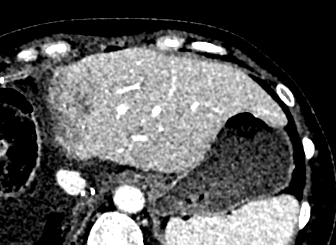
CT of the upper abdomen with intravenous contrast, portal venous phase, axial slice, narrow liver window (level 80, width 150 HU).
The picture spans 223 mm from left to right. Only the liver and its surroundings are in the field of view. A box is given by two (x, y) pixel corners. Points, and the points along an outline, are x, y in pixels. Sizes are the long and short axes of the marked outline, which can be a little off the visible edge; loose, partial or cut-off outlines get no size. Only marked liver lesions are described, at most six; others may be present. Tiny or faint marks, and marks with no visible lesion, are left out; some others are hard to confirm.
On this image: A hypoattenuating lesion is seen in the liver; it measures about 13 by 10 mm on this slice. Its attenuation is about 70 HU; the adjacent liver is about 105 HU. Location on the image: (75, 93)-(90, 112).
Conclusion: Hypoattenuating lesion in the liver, up to 1.3 cm here.